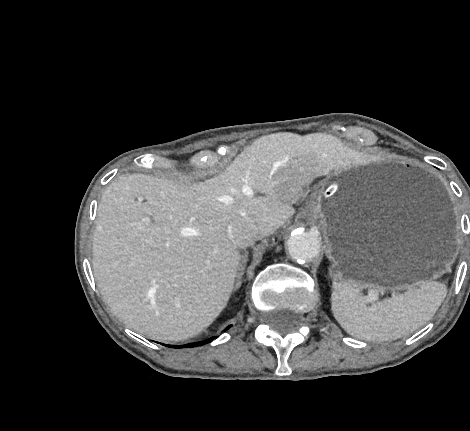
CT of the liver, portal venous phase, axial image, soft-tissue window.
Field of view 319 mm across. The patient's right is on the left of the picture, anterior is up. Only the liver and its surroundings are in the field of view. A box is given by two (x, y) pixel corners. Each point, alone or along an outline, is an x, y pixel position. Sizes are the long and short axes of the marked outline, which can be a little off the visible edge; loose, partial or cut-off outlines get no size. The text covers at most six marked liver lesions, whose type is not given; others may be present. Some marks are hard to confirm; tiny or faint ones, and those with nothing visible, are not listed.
{"findings": "Ovoid hypoattenuating lesion mainly in the left lobe, about 3.9 x 2.4 cm.", "appearance": "It measures about 90 HU against about 115 HU in the liver around it.", "position": "Its bounding box is (273, 155)-(314, 204).", "impression": "Ovoid hypoattenuating lesion mainly in the left lobe, 3.9 cm on this slice."}